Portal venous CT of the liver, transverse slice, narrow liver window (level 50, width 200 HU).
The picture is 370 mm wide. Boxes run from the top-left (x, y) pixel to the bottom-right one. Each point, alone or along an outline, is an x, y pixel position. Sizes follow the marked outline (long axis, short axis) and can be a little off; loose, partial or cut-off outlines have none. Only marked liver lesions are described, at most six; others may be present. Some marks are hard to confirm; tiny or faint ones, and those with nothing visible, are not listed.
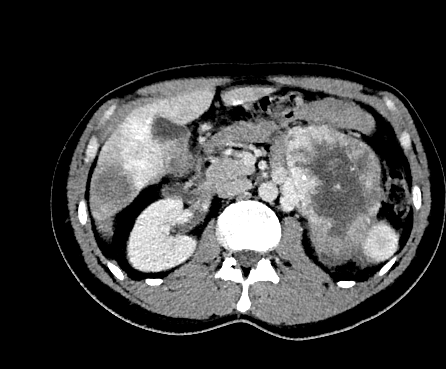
- Findings: This slice shows a rounded hypoattenuating, poorly enhancing mass in the right liver lobe, subcapsular, about 3.9 x 3.6 cm.
- Appearance: It measures about 50 HU against about 80 HU in the liver around it.
- Position: It lies within (91, 162) to (133, 206).
- Impression: Rounded hypoattenuating, poorly enhancing mass in the right liver lobe, 3.9 cm on this slice.